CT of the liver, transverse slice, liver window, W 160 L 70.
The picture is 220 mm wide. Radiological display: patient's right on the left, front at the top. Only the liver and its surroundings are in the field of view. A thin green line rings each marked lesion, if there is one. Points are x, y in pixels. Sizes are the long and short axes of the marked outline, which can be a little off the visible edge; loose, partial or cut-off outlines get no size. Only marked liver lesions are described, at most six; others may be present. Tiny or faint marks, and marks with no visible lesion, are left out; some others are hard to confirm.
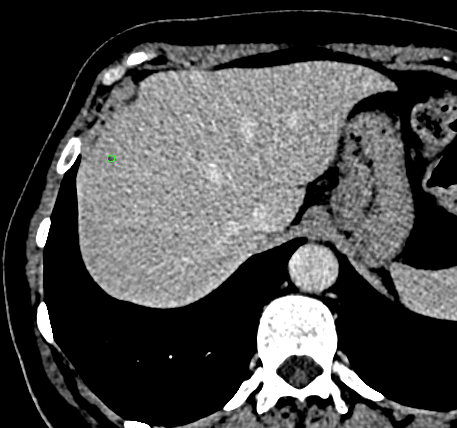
{"findings": "There is a hypoattenuating focal lesion in the right liver lobe, measuring about 0.3 cm. It is too small to characterize.", "impression": "Hypoattenuating focal lesion in the right liver lobe, up to 3 mm here."}